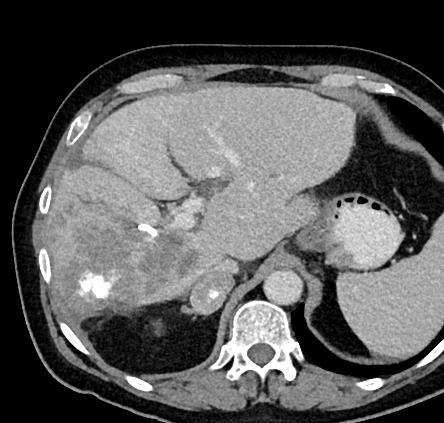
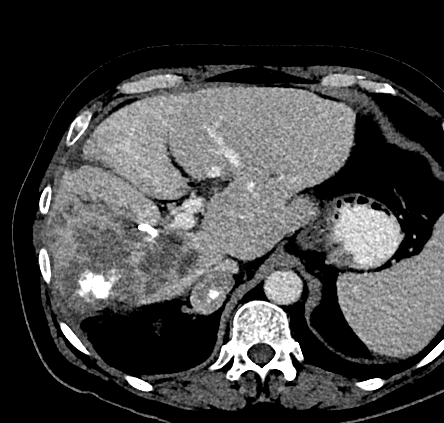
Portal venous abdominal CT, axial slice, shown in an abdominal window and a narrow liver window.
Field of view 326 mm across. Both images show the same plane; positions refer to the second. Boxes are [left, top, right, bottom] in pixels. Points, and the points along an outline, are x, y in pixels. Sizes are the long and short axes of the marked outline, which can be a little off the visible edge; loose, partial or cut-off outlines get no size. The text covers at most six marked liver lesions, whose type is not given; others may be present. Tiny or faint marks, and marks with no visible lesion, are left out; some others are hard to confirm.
A large lesion is seen mainly in the right lobe, abutting the liver capsule. Position: (122, 277).